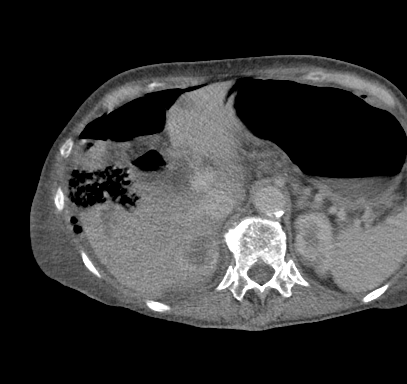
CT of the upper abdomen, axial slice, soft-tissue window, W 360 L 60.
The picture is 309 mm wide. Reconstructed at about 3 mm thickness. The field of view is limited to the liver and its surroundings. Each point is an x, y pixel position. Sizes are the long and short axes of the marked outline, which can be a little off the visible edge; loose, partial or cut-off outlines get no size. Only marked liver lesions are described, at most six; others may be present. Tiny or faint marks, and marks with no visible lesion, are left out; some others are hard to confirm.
Findings: This slice shows a hypoattenuating lesion in the right lobe. It is larger on the slices above. It is hypoattenuating to the liver parenchyma by about 30 HU (40 versus 70 HU). Position: (108, 216).
Conclusion: Hypoattenuating lesion in the right lobe.